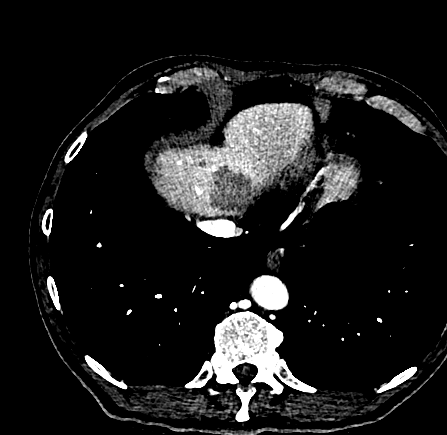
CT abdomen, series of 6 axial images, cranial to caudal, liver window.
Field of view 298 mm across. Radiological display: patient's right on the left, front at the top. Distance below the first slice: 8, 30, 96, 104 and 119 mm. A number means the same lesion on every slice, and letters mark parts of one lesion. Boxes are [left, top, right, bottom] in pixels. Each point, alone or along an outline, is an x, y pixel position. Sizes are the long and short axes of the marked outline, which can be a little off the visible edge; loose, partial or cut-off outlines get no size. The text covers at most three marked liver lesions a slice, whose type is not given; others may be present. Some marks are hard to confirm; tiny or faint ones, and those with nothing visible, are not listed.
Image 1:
(1) This slice shows a hypoattenuating mass lesion mostly in the left hepatic lobe, about 32 x 31 mm. Its attenuation is about 95 HU; the adjacent liver is about 150 HU. It is well defined. Its bounding box is [209, 166, 252, 211].
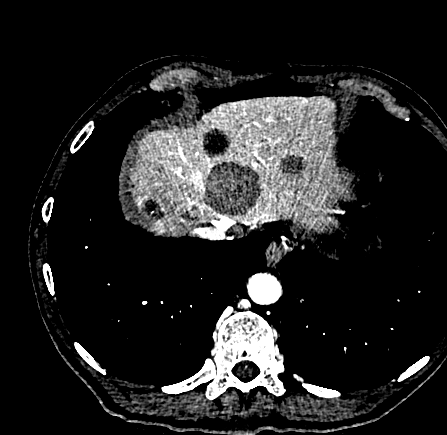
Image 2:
This slice shows four marked liver lesions. (1) 39 x 38 mm round hypoattenuating lesion mainly in the left lobe, within [205, 162, 259, 215]. (2) Hypoattenuating focal lesion in the liver, subcapsular, at (149, 213). (3) 18 x 17 mm rounded hypoattenuating focal lesion in the left hepatic lobe, within [204, 130, 228, 155]. Lesion 1's attenuation is about 85 HU; the adjacent liver is about 145 HU. It is well defined.
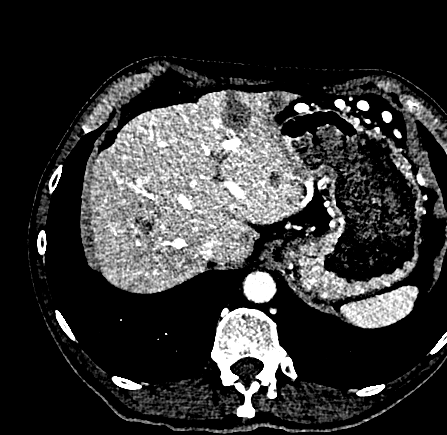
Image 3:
Four focal liver lesions are marked on this slice. (4) 26 x 20 mm oval hypoattenuating focal lesion in the left liver lobe, within [222, 93, 251, 130]. (2) Hypoattenuating focal lesion in the right hepatic lobe, at (146, 224). It is larger on the slices above. (5) 9 mm hypoattenuating lesion in the left lobe, within [271, 96, 282, 107]. Lesion 5 is too small to characterize. Lesion 4 is hypoattenuating to the liver parenchyma by about 55 HU (85 versus 140 HU).
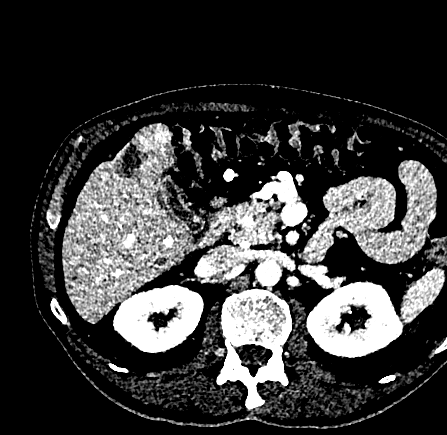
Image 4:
(6) An oval hypoattenuating focal lesion is seen mostly in the right hepatic lobe; it measures about 24 x 15 mm on this slice. Its attenuation is about 50 HU; the adjacent liver is about 140 HU. Location on the image: [116, 145, 144, 178].
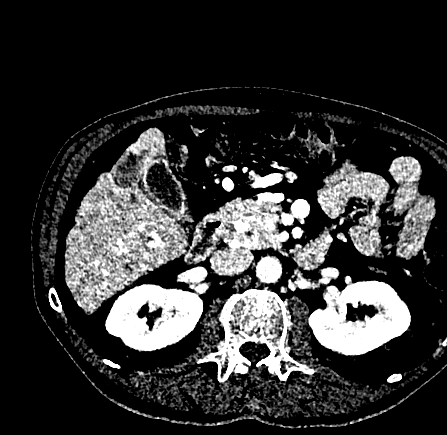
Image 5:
This slice shows two marked liver lesions. (6) Oval hypoattenuating lesion, 27 x 18 mm, mostly in the right hepatic lobe, subcapsular, within [113, 151, 144, 186]. (7) Hypoattenuating lesion, in the right hepatic lobe, at (132, 198). It is larger on the slices below. Lesion 6 measures about 70 HU against about 140 HU in the liver around it. Its attenuation is heterogeneous, from about 30 to 105 HU.
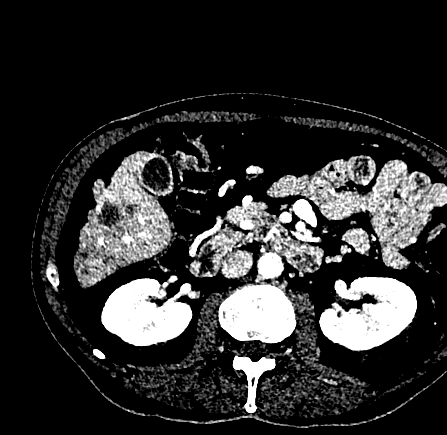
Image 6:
Two marked liver lesions are seen on this slice. (7) 16 x 15 mm rounded hypoattenuating lesion in the right hepatic lobe, within [98, 202, 120, 225]. (8) Hypoattenuating lesion, in the right hepatic lobe, at (130, 208). Lesion 7 measures about 45 HU against about 130 HU in the liver around it.
Conclusion: The scan holds more than 15 marked liver lesions in both lobes. The largest spans 37 mm transverse, 36 mm anteroposterior and 29 mm craniocaudal, volume about 20 mL.